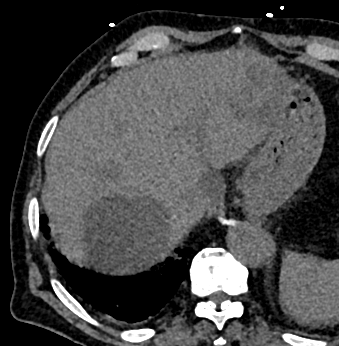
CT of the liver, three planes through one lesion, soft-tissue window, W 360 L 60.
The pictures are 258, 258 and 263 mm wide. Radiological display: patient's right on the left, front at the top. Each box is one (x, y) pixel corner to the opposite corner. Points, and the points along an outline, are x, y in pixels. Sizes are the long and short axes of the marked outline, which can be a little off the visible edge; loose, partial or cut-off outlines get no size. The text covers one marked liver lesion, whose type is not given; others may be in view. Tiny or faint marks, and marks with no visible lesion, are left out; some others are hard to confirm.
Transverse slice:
Focal lesion in the liver, abutting the liver capsule, about 2.0 x 1.7 cm. Location on the image: (200, 170) to (222, 194).
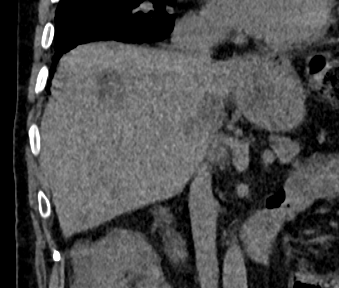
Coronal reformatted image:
2.4 x 1.8 cm. Position: (199, 95) to (222, 125).
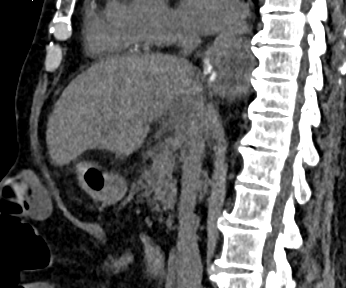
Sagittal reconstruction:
2.4 x 1.8 cm. Its bounding box is (170, 95) to (193, 125).
IMPRESSION: The lesion spans 18 mm transverse, 21 mm anteroposterior and 24 mm craniocaudal, volume about 4.3 mL.